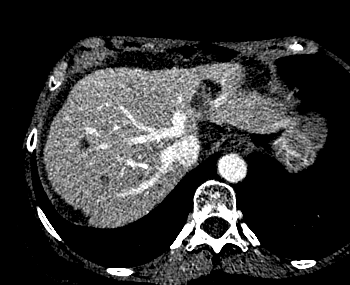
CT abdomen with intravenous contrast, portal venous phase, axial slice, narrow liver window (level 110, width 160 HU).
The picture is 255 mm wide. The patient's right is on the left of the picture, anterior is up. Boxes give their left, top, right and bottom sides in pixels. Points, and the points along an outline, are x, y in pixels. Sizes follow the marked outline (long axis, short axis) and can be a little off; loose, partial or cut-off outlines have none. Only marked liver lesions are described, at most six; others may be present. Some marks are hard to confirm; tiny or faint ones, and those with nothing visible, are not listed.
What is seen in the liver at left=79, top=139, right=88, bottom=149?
Hypoattenuating lesion in the right hepatic lobe, about 8 mm. It is too small to characterize.
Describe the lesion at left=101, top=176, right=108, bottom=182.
Hypoattenuating lesion in the right lobe, about 7 by 5 mm. At this size it is too small to characterize.
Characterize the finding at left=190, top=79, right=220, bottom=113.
Ovoid hypoattenuating lesion mostly in the left hepatic lobe, about 26 by 16 mm. It is hypoattenuating to the liver parenchyma by about 50 HU (70 versus 120 HU). It enhances only in part, measuring from about 30 to 100 HU.